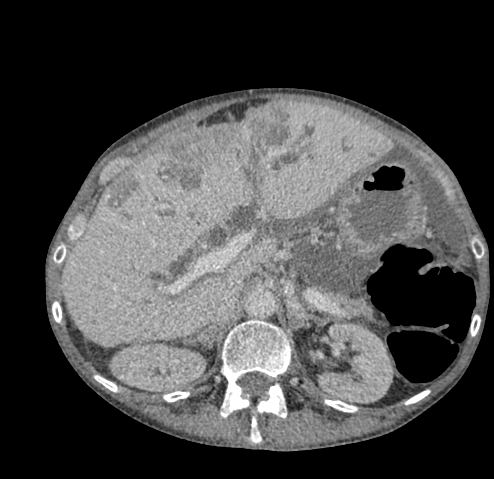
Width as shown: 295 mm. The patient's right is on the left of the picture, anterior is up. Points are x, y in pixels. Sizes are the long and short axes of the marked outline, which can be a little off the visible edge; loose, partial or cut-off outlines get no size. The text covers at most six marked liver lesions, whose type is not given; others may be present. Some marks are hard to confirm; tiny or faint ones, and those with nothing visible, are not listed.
CT abdomen, portal venous phase, transverse slice, soft-tissue window, W 400 L 40.
This slice shows two marked liver lesions. (1) Large hypoattenuating mass, mostly in the left hepatic lobe, abutting the liver capsule, at (186, 151). (2) Ovoid hypoattenuating lesion, 22 by 13 mm, mostly in the right hepatic lobe, at (123, 188). Lesion 1 is hypoattenuating to the liver parenchyma by about 25 HU (75 versus 100 HU). It may consist of adjoining lesions.